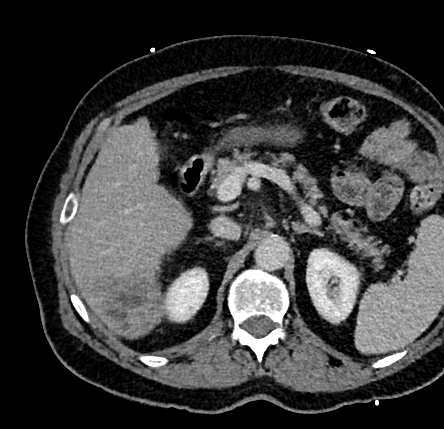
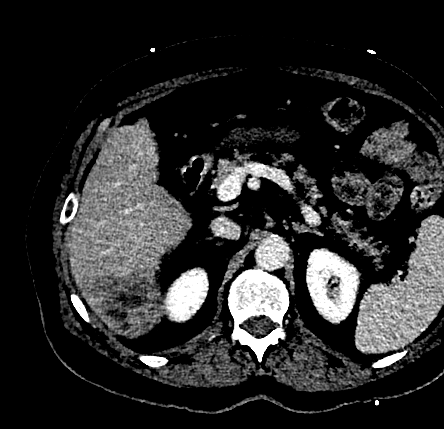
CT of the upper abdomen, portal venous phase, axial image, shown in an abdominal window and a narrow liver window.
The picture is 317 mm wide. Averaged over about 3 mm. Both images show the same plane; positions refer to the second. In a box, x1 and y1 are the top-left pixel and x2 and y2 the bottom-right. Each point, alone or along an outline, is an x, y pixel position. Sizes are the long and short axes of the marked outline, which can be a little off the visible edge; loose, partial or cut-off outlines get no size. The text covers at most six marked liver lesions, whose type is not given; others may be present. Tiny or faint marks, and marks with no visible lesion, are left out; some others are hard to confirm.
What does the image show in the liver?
A hypoattenuating lesion is seen in the right lobe, posteriorly.
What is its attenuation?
It is hypoattenuating to the liver parenchyma by about 25 HU (50 versus 75 HU). It enhances only in part, measuring from about 10 to 75 HU.
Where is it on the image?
It lies at (123, 302).